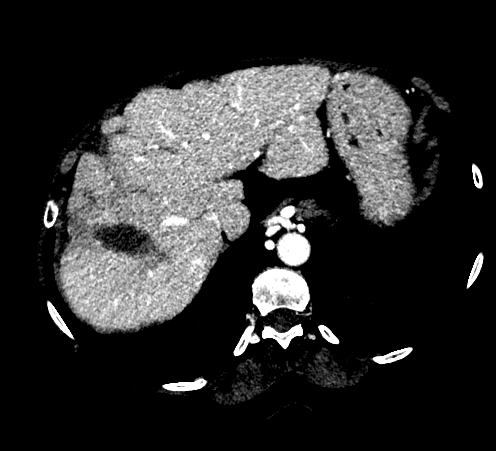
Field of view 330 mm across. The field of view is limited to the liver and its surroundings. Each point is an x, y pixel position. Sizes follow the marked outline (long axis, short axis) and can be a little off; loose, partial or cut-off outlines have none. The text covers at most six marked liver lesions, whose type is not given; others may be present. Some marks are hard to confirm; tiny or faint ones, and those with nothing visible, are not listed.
Portal venous CT of the liver, axial image, narrow liver window (level 120, width 180 HU).
On this image: Hypoattenuating lesion in the right hepatic lobe. Its attenuation is about 55 HU; the adjacent liver is about 140 HU. It is partially enhancing, ranging from about 25 to 115 HU. Location on the image: (128, 239).
Conclusion: Hypoattenuating lesion in the right hepatic lobe.